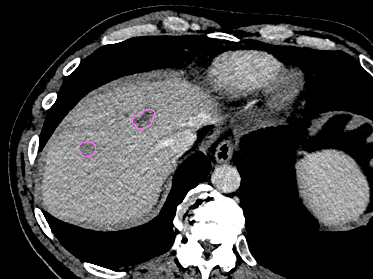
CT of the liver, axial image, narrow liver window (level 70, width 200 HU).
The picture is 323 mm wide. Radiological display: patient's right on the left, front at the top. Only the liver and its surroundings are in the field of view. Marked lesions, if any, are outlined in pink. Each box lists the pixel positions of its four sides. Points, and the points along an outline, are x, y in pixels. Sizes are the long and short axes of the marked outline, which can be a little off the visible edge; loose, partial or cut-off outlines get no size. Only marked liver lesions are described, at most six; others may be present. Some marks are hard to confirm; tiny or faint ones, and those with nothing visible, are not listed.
Findings: Two focal liver lesions are marked on this slice. (1) 20 by 12 mm oval hypoattenuating lesion in the liver, at (143, 120). (2) Hypoattenuating lesion, 13 by 12 mm, in the right liver lobe, at (86, 149). Lesion 1's attenuation is about 45 HU; the adjacent liver is about 85 HU.
Conclusion: Two liver lesions, the largest 2.0 cm on this slice.